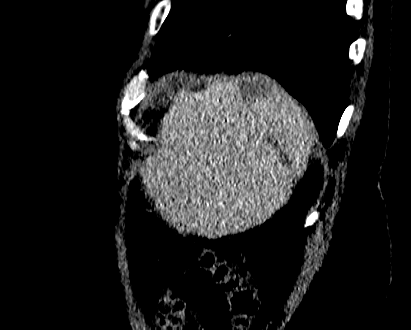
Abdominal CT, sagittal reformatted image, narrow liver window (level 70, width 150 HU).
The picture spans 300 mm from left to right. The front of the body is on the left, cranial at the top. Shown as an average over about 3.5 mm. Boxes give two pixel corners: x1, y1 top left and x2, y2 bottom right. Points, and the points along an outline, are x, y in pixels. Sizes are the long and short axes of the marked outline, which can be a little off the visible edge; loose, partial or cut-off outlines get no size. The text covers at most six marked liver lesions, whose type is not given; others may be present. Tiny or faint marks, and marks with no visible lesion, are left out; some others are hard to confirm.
Three marked liver lesions are seen on this plane. (1) Oval hypoattenuating lesion, 2.4 x 1.8 cm, in the right liver lobe, within x1=238 y1=77 x2=269 y2=102. (2) Hypoattenuating lesion, 1.1 x 1.0 cm, in the right hepatic lobe, within x1=190 y1=79 x2=204 y2=91. (3) Hypoattenuating lesion, in the right liver lobe, posteriorly, at (269, 139). Only its margin lies in this plane. Lesion 1's attenuation is about 50 HU; the adjacent liver is about 80 HU.